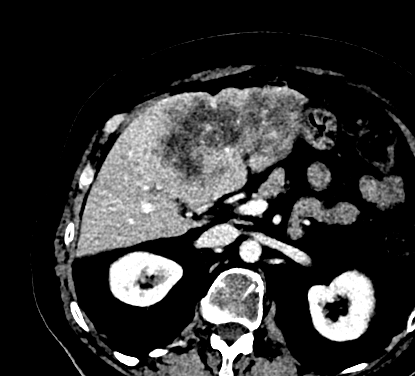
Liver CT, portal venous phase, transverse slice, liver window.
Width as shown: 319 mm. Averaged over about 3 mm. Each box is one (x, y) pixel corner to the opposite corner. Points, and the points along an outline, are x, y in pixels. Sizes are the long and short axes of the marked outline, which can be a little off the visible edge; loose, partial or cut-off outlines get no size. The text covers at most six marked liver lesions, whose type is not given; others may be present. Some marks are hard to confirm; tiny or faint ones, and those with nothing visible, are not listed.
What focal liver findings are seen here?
This slice shows a lobulated hypoattenuating lesion mainly in the left lobe, about 11.6 x 7.1 cm overall.
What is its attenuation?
It measures about 55 HU against about 95 HU in the liver around it. It enhances only in part, measuring from about 25 to 90 HU. It could be a cluster of lesions or two adjacent lesions that have merged.
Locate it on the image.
It lies within (155, 90) to (298, 186).